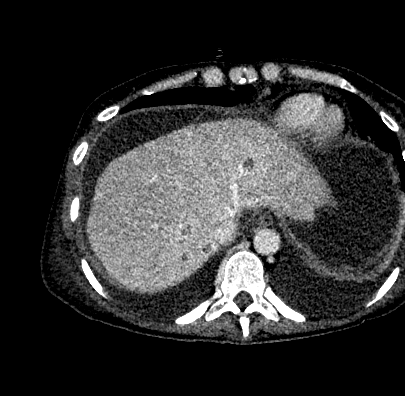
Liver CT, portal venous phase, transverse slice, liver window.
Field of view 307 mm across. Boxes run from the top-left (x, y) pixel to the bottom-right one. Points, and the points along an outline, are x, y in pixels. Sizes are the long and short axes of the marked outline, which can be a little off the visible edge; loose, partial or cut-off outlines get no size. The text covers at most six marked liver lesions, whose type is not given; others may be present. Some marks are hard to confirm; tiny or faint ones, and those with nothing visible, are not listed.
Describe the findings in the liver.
Four focal liver lesions are marked on this slice. (1) 9 mm hypoattenuating lesion in the left hepatic lobe, within (243, 158) to (252, 168). (2) Hypoattenuating focal lesion in the liver, at (206, 248). It is larger on the slices below. (3) Hypoattenuating focal lesion in the right liver lobe, at (185, 231). This slice passes near its lower end. (4) Hypoattenuating focal lesion in the right liver lobe, posteriorly, at (184, 257). It is larger on the slices above.